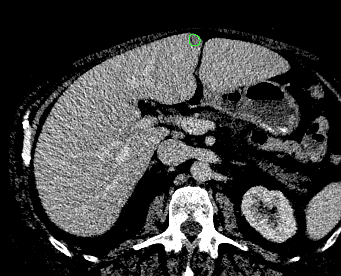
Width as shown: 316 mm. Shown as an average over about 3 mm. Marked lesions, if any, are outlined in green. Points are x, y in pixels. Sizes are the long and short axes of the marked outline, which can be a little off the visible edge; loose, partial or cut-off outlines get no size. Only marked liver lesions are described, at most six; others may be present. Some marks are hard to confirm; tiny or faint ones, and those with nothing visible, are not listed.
Liver CT, transverse slice, narrow liver window (level 60, width 160 HU).
A rounded hypoattenuating lesion is seen in the left liver lobe, abutting the liver capsule; it measures about 10 x 9 mm on this slice. It measures about 50 HU against about 70 HU in the liver around it.